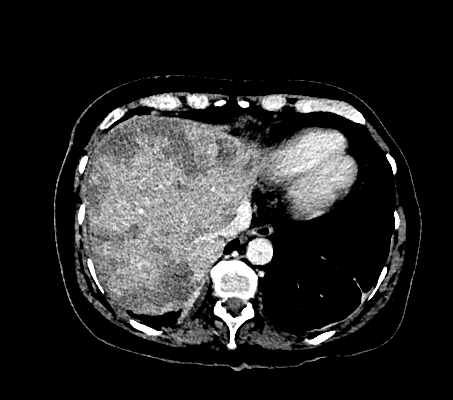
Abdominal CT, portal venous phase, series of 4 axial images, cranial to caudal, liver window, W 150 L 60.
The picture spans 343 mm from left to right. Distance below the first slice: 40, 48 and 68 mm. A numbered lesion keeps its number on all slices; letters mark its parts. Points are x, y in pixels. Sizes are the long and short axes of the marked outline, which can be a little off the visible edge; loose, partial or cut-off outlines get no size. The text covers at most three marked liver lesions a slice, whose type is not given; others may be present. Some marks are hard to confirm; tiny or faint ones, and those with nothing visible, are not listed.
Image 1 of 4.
One marked liver lesion appears as at least six separate parts on this slice. (1a) Hypoattenuating part in the liver, 86 x 33 mm overall, at (176, 147). (1b) Hypoattenuating part mostly in the right hepatic lobe, at (162, 276). (1c) Lobulated hypoattenuating part, in the right liver lobe, at (99, 236). Part 1a's attenuation is about 55 HU; the adjacent liver is about 80 HU. It could be a cluster of lesions or two adjacent lesions that have merged.
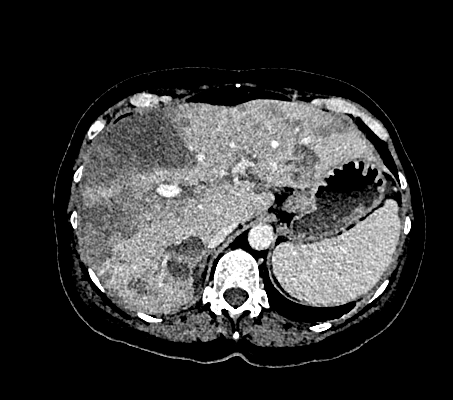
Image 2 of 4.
This slice shows eight marked areas, which belong to five liver lesions. (1a) 86 x 52 mm poorly enhancing, hypoattenuating part in the liver, at (148, 140). (1b) Large lobulated hypoattenuating part in the right lobe, at (100, 222). (1c) 36 x 26 mm oval hypoattenuating, poorly enhancing part in the liver, at (180, 259). Part 1a's attenuation is about 40 HU; the adjacent liver is about 80 HU.
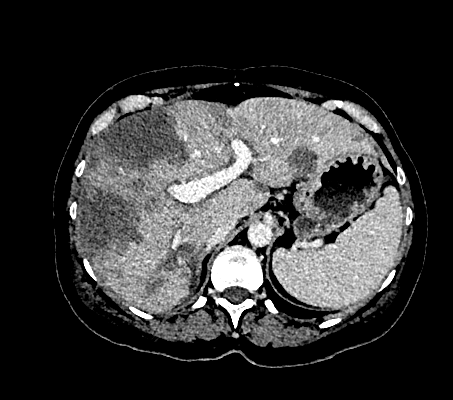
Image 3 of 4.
This slice shows six marked areas, which belong to five liver lesions. (1a) Large poorly enhancing, hypoattenuating part mainly in the right lobe, at (108, 222). (1b) Poorly enhancing, hypoattenuating part, in the liver, at (184, 257). (2) Rounded hypoattenuating, poorly enhancing focal lesion, 26 x 23 mm, in the left lobe, at (303, 162). Part 1a is hypoattenuating to the liver parenchyma by about 35 HU (40 versus 75 HU). It could be a cluster of lesions or two adjacent lesions that have merged.
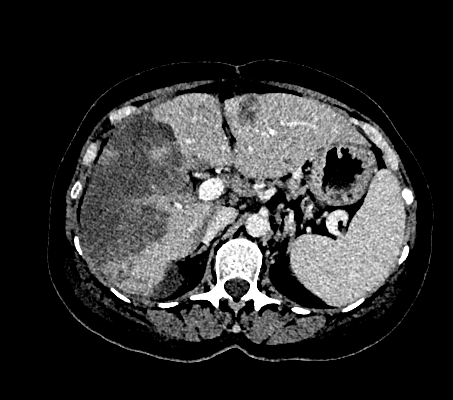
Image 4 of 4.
At least two marked liver lesions are seen on this slice. (1) Poorly enhancing, hypoattenuating mass mostly in the right hepatic lobe, 132 x 72 mm overall, at (117, 221). (3) 23 x 17 mm hypoattenuating, poorly enhancing lesion in the left liver lobe, at (249, 108). Lesion 1 is hypoattenuating to the liver parenchyma by about 40 HU (35 versus 75 HU). It may consist of adjoining lesions.
IMPRESSION: Marked liver lesions in both lobes; areas that are separate on one slice join above or below it.